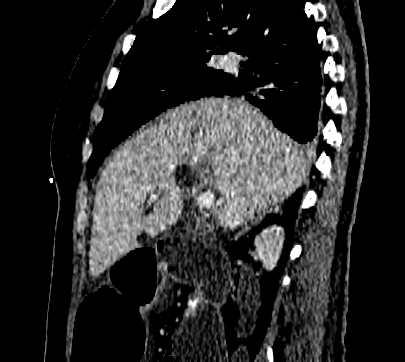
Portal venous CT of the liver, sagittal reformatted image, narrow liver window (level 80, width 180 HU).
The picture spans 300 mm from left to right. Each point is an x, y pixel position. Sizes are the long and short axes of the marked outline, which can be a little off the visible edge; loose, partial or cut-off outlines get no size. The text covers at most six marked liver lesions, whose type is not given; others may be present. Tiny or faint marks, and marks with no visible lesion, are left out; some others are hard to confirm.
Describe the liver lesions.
Two marked liver lesions are seen on this plane. (1) Hypoattenuating mass, 3.1 x 2.1 cm, in the liver, at (187, 176). (2) 1.1 x 1.0 cm hypoattenuating focal lesion in the liver, subcapsular, at (144, 239).
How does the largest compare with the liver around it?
Lesion 1 measures about 35 HU against about 95 HU in the liver around it. It enhances only in part, measuring from about -5 to 75 HU.